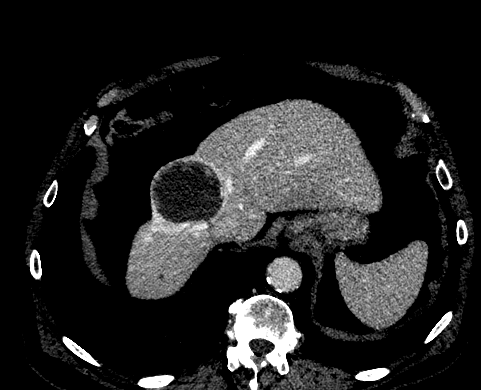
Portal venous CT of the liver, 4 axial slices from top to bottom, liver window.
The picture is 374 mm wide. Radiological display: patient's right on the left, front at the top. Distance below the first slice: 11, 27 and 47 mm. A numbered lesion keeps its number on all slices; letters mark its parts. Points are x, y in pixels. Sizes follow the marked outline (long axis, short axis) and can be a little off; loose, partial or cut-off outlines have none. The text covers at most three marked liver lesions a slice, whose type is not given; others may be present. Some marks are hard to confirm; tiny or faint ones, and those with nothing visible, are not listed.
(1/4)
(1) There is a poorly enhancing, hypoattenuating mass in the liver, measuring about 5.9 x 5.0 cm. It measures about 40 HU against about 130 HU in the liver around it.
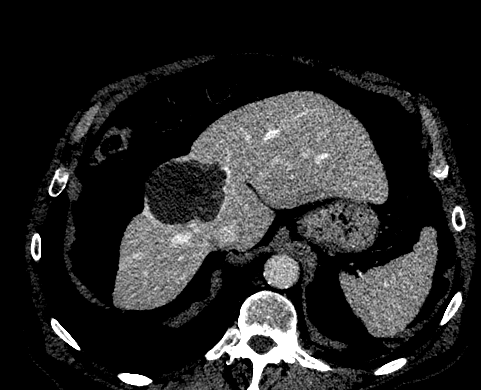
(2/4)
(1) Ovoid hypoattenuating mass in the liver, abutting the liver capsule, about 6.6 x 5.0 cm. It is hypoattenuating to the liver parenchyma by about 90 HU (40 versus 130 HU). It is well circumscribed.
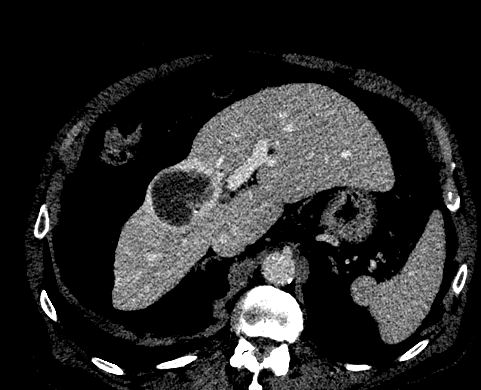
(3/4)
(1) This slice shows a rounded poorly enhancing, hypoattenuating lesion in the liver, about 4.9 x 4.3 cm. It is hypoattenuating to the liver parenchyma by about 85 HU (50 versus 135 HU). It is well defined.
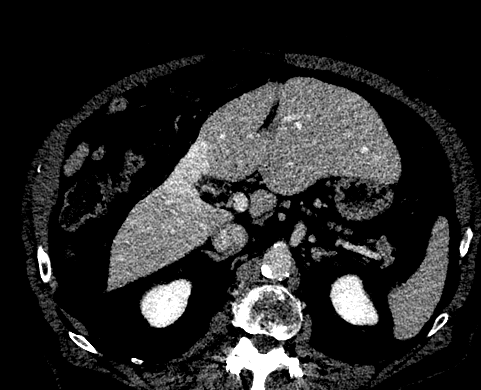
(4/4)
No liver lesion is outlined on this slice. The liver measures about 125 HU.
Impression: These slices show one marked liver lesion. It has a longest axial diameter of 66 mm over all slices, spans 56 mm from top to bottom and holds about 95 mL.